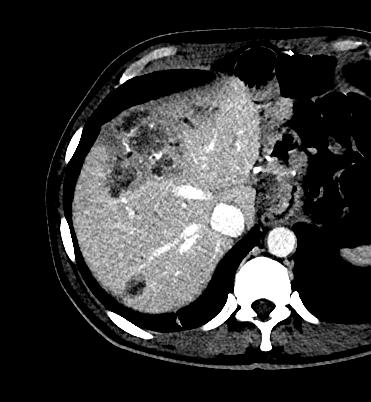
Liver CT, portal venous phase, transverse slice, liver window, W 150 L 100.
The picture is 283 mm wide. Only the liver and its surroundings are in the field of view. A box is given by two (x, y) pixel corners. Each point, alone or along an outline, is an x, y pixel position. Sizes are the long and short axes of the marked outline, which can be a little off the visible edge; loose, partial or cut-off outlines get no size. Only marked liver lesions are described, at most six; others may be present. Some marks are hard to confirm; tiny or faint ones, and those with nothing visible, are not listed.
{"findings": "Three marked liver lesions are seen on this slice. (1) 73 x 56 mm hypoattenuating mass mostly in the right hepatic lobe, within (105, 110)-(177, 197). (2) Ovoid hypoattenuating lesion, 18 x 14 mm, in the right hepatic lobe, toward the back, within (125, 276)-(145, 296). (3) Hypoattenuating lesion, in the liver, at (198, 111).", "appearance": "Lesion 1 is hypoattenuating to the liver parenchyma by about 40 HU (80 versus 120 HU). It enhances unevenly, from about 45 to 120 HU.", "impression": "Multiple liver lesions, up to 7.3 cm here. All are hypoattenuating to the liver."}